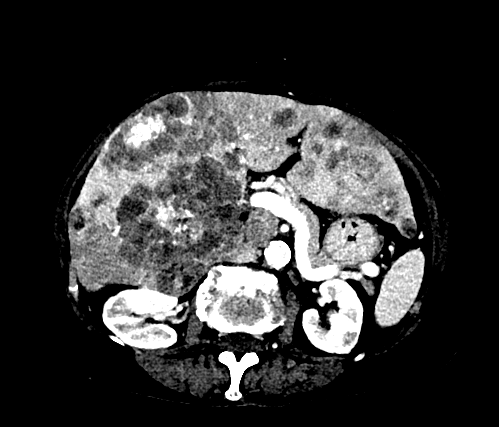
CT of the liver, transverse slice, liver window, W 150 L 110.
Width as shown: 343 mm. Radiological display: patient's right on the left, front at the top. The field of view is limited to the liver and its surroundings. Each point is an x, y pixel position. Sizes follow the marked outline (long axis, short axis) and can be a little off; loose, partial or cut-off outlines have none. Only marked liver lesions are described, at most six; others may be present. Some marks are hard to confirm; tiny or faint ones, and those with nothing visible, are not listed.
There are nine marked areas on this slice; they are parts of two liver lesions. (1a) Lobulated heterogeneous part in the liver, 138 x 87 mm overall, at (190, 217). (1b) Lobulated hypoattenuating part in the left lobe, at (364, 164). (1c) Hypoattenuating part, in the left hepatic lobe, at (385, 200). (1d) Oval hypoattenuating part, 16 x 12 mm, in the left liver lobe, at (284, 118). (2) 14 x 11 mm hypoattenuating focal lesion in the right lobe, at (77, 219). (1e) Hypoattenuating part, 12 x 11 mm, in the left liver lobe, at (333, 129). Part 1a's attenuation is heterogeneous, from about 55 to 165 HU. It may consist of adjoining lesions.